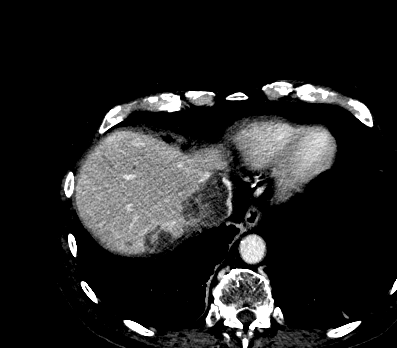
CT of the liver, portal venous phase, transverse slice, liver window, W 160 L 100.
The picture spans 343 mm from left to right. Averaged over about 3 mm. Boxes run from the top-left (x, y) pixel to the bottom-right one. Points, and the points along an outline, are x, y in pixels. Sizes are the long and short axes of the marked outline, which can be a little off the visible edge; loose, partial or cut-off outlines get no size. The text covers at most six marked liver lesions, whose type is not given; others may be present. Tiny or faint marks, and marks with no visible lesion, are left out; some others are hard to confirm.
One marked liver lesion appears as two separate parts on this slice. (1a) Hypoattenuating part in the liver, subcapsular, at (204, 210). (1b) Round hypoattenuating part, 26 by 22 mm, in the right lobe, posteriorly, abutting the liver capsule, within (144, 230) to (172, 256). Part 1a measures about 60 HU against about 110 HU in the liver around it.